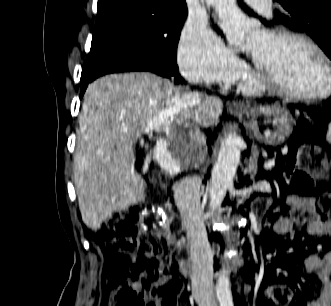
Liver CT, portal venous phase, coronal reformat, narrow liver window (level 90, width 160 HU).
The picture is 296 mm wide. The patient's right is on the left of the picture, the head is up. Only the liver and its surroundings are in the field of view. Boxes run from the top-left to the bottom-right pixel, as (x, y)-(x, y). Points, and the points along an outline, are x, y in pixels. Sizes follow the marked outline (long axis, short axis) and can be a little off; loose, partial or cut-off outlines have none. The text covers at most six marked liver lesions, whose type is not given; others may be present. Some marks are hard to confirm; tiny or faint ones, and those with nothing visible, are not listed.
Description: This plane shows a lobulated hypoattenuating lesion in the liver. It measures about 75 HU against about 105 HU in the liver around it. Its outline is notched, as when neighboring lesions touch. It lies at (181, 149).
IMPRESSION: Lobulated hypoattenuating lesion in the liver.